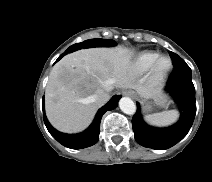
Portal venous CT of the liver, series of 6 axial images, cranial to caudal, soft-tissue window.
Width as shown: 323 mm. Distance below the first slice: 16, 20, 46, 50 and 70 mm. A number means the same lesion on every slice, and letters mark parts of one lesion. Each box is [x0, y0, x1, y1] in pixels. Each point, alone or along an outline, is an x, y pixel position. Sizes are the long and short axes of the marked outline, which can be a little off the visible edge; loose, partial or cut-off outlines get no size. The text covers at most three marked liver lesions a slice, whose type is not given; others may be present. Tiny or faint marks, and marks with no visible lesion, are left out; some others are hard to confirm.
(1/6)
Two focal liver lesions are marked on this slice. (1) Large hypoattenuating mass lesion, in the liver, at (82, 82). (2) 12 by 10 mm rounded hypoattenuating lesion in the right hepatic lobe, within [52, 96, 58, 102]. Lesion 1 measures about 85 HU against about 110 HU in the liver around it. Its outline is notched, as when neighboring lesions touch.
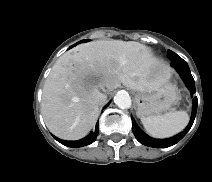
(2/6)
This slice shows at least four marked liver lesions. (1) Lobulated hypoattenuating mass, 102 by 62 mm overall, in the liver, within [63, 59, 119, 102]. (3) 36 by 22 mm ovoid hypoattenuating lesion in the left liver lobe, within [146, 62, 165, 81]. (4) Round hypoattenuating focal lesion, 10 by 9 mm, in the left liver lobe, within [133, 76, 139, 81]. Lesion 1 measures about 90 HU against about 115 HU in the liver around it. It may consist of adjoining lesions.
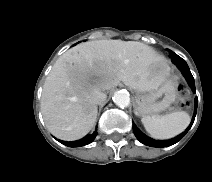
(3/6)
This slice shows at least three marked liver lesions. (1) Large lobulated hypoattenuating mass, in the liver, at (85, 77). (3) Ovoid hypoattenuating mass, 36 by 23 mm, in the left hepatic lobe, within [147, 61, 166, 79]. (4) 9 mm hypoattenuating lesion in the left liver lobe, within [134, 76, 138, 80]. Lesion 1's attenuation is about 90 HU; the adjacent liver is about 115 HU. It could be a cluster of lesions or two adjacent lesions that have merged.
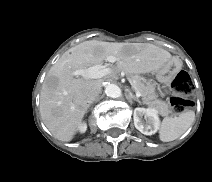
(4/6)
At least four marked liver lesions are seen on this slice. (1) Oval hypoattenuating mass lesion in the left lobe, at (126, 51). This slice passes near its lower end. (5) Hypoattenuating mass lesion in the right liver lobe, at (52, 82). (6) Round hypoattenuating lesion, 20 by 18 mm, mainly in the left lobe, within [92, 45, 104, 57]. Lesion 1's attenuation is about 90 HU; the adjacent liver is about 120 HU.
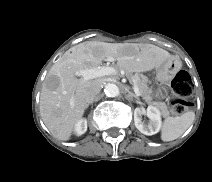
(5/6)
This slice shows at least five marked areas, which belong to at least four liver lesions. (5) 26 by 25 mm round hypoattenuating focal lesion in the right lobe, within [44, 75, 60, 90]. (1a) Ovoid hypoattenuating part, in the left liver lobe, at (127, 50). It is larger on the slices above. (6) 22 by 21 mm round hypoattenuating focal lesion mainly in the left lobe, within [91, 45, 104, 57]. Lesion 5 measures about 80 HU against about 115 HU in the liver around it.
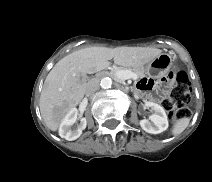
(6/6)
At least two marked liver lesions are seen on this slice. (7) Hypoattenuating lesion, 36 by 20 mm, in the right liver lobe, within [53, 100, 68, 120]. (8) 16 by 13 mm hypoattenuating lesion in the right liver lobe, within [77, 74, 84, 83]. Lesion 7 measures about 90 HU against about 115 HU in the liver around it.
Impression: More than 15 liver lesions are marked in the scan in both lobes.